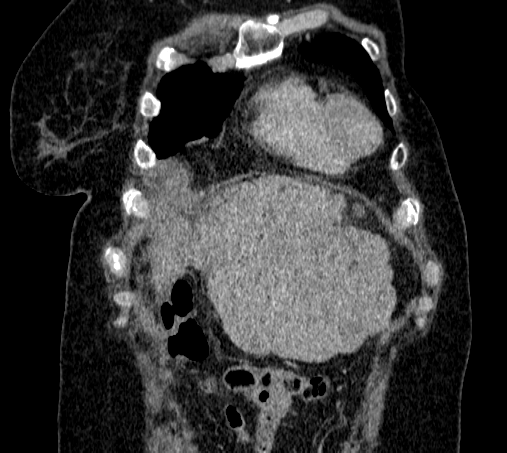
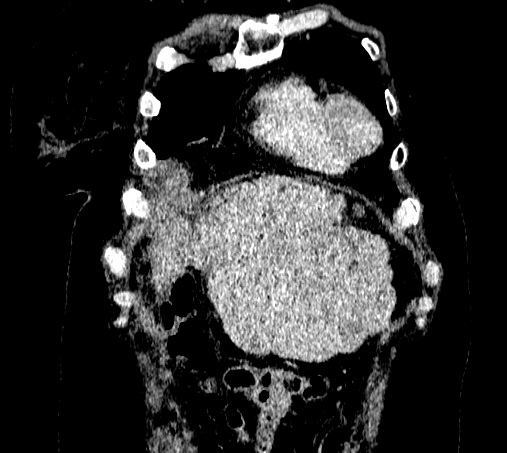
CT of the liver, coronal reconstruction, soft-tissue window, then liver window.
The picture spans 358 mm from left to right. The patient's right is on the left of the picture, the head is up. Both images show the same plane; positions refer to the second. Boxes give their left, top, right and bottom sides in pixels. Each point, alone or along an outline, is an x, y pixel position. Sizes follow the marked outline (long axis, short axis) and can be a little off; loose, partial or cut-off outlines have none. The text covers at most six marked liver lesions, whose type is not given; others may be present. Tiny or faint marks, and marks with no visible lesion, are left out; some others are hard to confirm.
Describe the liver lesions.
Hypoattenuating lesion in the left liver lobe, about 0.9 cm. At this size it is too small to characterize.
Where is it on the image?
Its bounding box is left=347, top=260, right=358, bottom=271.